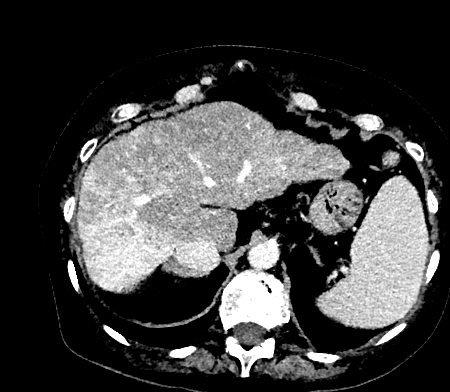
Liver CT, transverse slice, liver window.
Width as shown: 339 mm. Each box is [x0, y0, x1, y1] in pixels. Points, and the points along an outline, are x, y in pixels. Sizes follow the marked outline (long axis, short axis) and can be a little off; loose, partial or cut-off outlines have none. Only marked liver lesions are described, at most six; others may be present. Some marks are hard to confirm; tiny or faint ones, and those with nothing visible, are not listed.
This slice shows at least two marked liver lesions. (1) Hypoattenuating lesion mainly in the right lobe, at (170, 218). (2) Slightly hypoattenuating lesion, in the right hepatic lobe, at (92, 198). Lesion 1 measures about 75 HU against about 100 HU in the liver around it.